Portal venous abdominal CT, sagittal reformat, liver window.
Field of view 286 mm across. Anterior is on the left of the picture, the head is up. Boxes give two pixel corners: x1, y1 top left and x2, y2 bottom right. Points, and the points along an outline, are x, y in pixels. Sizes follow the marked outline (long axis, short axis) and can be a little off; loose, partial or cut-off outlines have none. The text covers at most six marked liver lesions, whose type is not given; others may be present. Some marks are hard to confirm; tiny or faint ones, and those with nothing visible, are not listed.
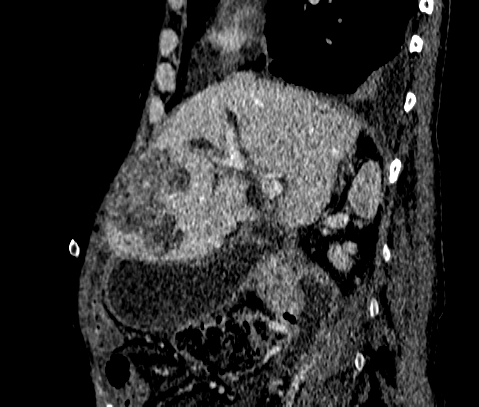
Large lobulated hypoattenuating mass lesion mostly in the left hepatic lobe. It measures about 60 HU against about 105 HU in the liver around it. It enhances only in part, measuring from about 30 to 95 HU. It may consist of adjoining lesions. Location on the image: (142, 211).